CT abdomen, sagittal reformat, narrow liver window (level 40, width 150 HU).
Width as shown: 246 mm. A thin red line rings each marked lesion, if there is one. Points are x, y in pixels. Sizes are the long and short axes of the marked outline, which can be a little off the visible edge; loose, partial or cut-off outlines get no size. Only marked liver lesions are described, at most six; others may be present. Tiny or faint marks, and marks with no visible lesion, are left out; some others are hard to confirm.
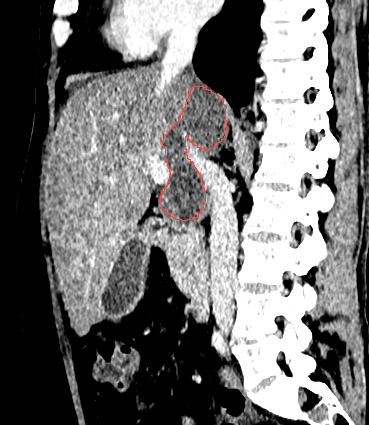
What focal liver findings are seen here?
This plane shows a hypoattenuating mass in the liver, about 9.0 x 3.6 cm overall.
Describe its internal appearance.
It is hypoattenuating to the liver parenchyma by about 25 HU (25 versus 50 HU). Its outline is notched, as when neighboring lesions touch.